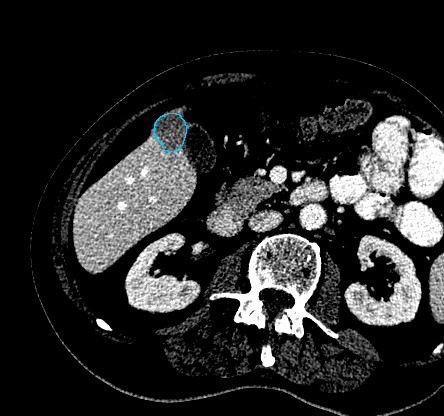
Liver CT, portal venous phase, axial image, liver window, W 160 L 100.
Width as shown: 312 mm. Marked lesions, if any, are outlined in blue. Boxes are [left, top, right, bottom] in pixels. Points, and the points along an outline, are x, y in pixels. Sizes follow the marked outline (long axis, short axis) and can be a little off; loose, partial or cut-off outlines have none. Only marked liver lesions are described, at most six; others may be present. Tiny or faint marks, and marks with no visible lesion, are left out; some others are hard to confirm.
{"findings": "There is a hypoattenuating lesion in the liver, subcapsular, measuring about 2.6 x 2.2 cm.", "appearance": "It measures about 70 HU against about 115 HU in the liver around it.", "impression": "Hypoattenuating lesion, 2.6 cm, in the liver."}